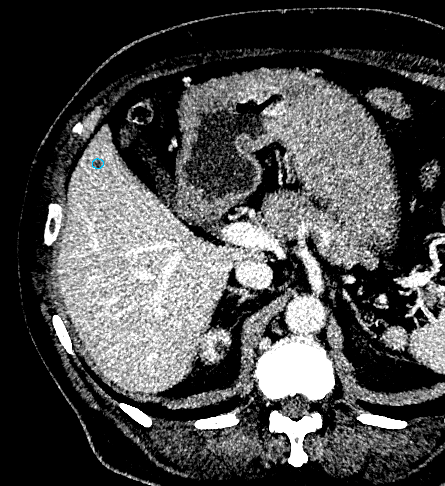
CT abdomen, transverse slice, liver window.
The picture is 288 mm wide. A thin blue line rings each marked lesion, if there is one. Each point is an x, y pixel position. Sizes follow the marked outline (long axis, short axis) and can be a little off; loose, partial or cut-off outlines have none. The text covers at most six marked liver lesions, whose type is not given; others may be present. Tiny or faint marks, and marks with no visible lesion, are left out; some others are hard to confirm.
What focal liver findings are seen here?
There is a hypoattenuating lesion in the right hepatic lobe, measuring about 6 mm. At this size it is too small to characterize.